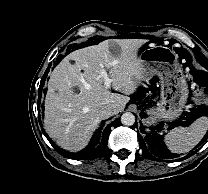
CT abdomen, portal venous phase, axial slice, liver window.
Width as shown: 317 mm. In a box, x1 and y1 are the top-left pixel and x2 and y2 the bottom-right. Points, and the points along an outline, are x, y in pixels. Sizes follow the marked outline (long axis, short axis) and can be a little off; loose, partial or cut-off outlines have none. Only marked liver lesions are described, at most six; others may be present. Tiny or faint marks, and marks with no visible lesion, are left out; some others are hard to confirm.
{"findings": "This slice shows five marked liver lesions. (1) 29 x 21 mm oval hypoattenuating lesion in the left lobe, within x1=108 y1=40 x2=121 y2=57. (2) Poorly enhancing, hypoattenuating focal lesion, 14 x 11 mm, in the right liver lobe, within x1=72 y1=86 x2=79 y2=93. (3) 9 x 7 mm hypoattenuating focal lesion in the liver, within x1=69 y1=60 x2=74 y2=64. (4) Hypoattenuating lesion, 5 mm, in the right liver lobe, within x1=55 y1=90 x2=57 y2=92. (5) Hypoattenuating focal lesion, 5 mm, in the liver, within x1=81 y1=70 x2=83 y2=72. Lesions 3, 4 and 5 are too small to characterize.", "appearance": "Lesion 1 is hypoattenuating to the liver parenchyma by about 35 HU (65 versus 100 HU).", "impression": "Multiple liver lesions in both lobes, up to 2.9 cm here. All are hypoattenuating to the liver."}